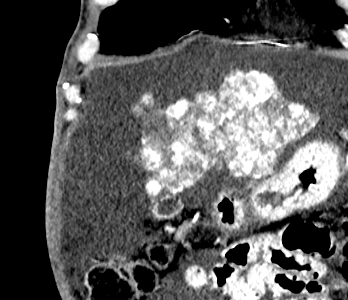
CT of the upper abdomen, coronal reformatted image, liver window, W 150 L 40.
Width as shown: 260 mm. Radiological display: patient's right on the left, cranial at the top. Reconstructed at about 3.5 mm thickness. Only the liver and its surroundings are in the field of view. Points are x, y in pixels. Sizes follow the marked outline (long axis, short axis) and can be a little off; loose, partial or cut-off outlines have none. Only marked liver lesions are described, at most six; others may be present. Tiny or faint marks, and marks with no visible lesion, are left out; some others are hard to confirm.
- Findings: One marked liver lesion appears as two separate parts on this plane. (1a) Large lobulated hyperattenuating part in the left lobe, at (244, 129). (1b) Hyperattenuating part in the liver, at (144, 99).
- Appearance: Part 1a is hyperattenuating to the liver parenchyma by about 65 HU (80 versus 15 HU). It is heterogeneous. Its outline is notched, as when neighboring lesions touch.